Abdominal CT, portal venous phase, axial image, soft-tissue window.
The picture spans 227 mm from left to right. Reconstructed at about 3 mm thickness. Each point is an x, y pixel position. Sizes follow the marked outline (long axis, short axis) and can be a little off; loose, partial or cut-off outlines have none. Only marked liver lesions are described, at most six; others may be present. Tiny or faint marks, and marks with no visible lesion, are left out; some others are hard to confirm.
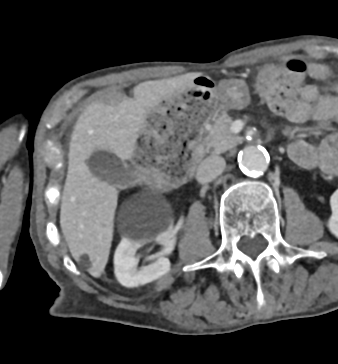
Findings: This slice shows two marked liver lesions. (1) Ovoid hypoattenuating lesion, 1.6 x 1.0 cm, in the right liver lobe, toward the front, at (110, 98). (2) Rounded hypoattenuating focal lesion, 1.0 x 0.8 cm, in the right lobe, toward the back, at (84, 262). Lesion 1 measures about 75 HU against about 110 HU in the liver around it.
IMPRESSION: Two liver lesions in the right lobe, the largest 1.6 cm on this slice.